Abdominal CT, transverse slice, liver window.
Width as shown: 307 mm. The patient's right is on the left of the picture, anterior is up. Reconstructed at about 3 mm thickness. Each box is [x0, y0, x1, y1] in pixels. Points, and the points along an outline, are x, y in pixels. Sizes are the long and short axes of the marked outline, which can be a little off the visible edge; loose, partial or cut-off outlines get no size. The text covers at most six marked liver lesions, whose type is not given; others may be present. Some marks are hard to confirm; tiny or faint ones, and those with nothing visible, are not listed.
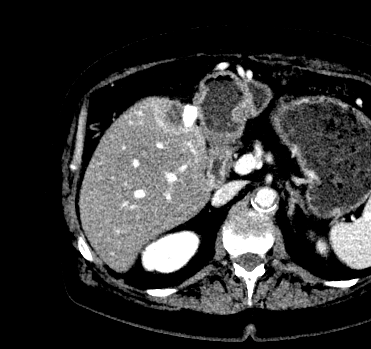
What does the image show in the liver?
Hypoattenuating lesion in the liver.
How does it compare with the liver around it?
It measures about 45 HU against about 95 HU in the liver around it.
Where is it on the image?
Position: (174, 116).